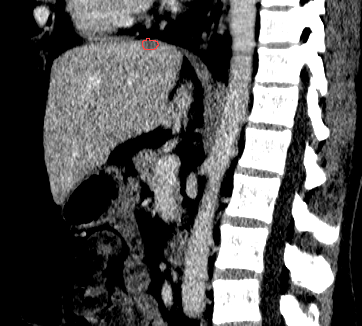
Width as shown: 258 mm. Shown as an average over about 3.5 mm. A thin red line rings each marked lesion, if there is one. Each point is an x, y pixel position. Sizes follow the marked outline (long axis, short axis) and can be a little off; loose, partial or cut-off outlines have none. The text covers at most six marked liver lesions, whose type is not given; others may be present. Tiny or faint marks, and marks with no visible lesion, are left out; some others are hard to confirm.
CT of the upper abdomen, sagittal reformatted image, liver window.
On this image: There is an oval hypoattenuating focal lesion in the left lobe, subcapsular, measuring about 10 x 7 mm.
Conclusion: Oval hypoattenuating focal lesion in the left lobe, up to 1.0 cm here.